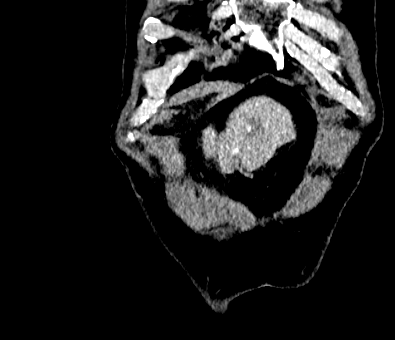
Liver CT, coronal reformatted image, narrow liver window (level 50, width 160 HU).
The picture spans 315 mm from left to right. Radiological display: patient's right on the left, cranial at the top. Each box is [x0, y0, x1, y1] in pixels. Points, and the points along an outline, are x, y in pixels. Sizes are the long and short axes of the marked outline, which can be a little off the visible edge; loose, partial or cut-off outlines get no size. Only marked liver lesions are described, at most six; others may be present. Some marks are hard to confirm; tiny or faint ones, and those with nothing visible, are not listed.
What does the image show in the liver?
This plane shows an oval hypoattenuating focal lesion in the left hepatic lobe, about 1.5 x 1.1 cm.
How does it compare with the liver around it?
It measures about 50 HU against about 75 HU in the liver around it.
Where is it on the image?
Its outline runs through 252,117 259,119 261,122 261,131 256,133 255,135 252,135 248,126 248,119.